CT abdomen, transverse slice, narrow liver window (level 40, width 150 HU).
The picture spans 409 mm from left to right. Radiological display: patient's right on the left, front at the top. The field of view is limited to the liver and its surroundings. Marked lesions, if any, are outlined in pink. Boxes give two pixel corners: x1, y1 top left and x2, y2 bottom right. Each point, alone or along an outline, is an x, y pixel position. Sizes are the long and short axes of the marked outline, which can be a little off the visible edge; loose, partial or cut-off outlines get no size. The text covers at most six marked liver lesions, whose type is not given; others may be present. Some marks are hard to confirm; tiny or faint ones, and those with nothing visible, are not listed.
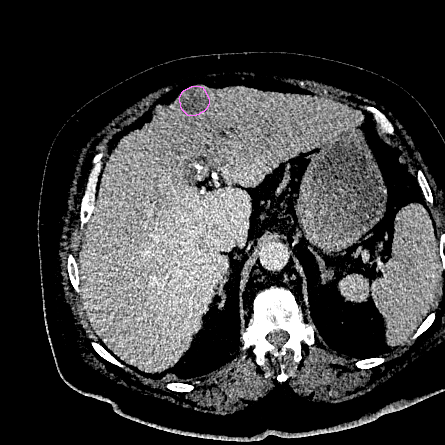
- Findings: Round focal lesion in the liver, abutting the liver capsule, about 28 by 26 mm.
- Impression: Round focal lesion in the liver, up to 2.8 cm here.